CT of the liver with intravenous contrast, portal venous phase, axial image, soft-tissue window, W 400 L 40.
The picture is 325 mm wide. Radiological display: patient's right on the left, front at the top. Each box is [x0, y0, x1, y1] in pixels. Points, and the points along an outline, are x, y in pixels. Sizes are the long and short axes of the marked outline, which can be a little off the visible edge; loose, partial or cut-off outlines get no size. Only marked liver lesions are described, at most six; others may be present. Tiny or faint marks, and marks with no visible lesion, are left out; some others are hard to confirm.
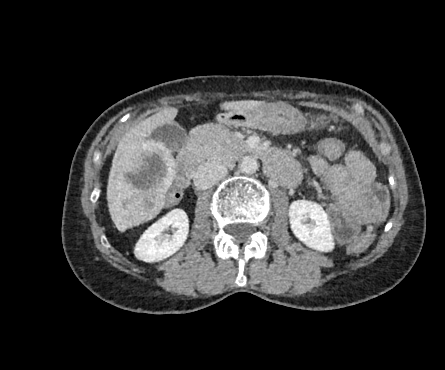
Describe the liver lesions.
A hypoattenuating mass lesion is seen in the right liver lobe.
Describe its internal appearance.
Its attenuation is about 90 HU; the adjacent liver is about 120 HU. It is partially enhancing, ranging from about 25 to 140 HU.
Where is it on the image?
Position: (151, 167).